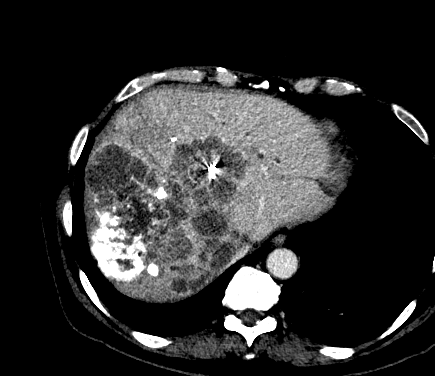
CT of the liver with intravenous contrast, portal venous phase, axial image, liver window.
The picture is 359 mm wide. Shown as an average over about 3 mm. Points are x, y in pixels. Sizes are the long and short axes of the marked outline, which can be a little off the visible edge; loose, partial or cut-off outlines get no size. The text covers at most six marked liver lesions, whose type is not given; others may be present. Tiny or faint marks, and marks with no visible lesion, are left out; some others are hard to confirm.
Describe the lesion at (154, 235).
Heterogeneous lesion in the liver, about 15.2 x 14.2 cm. A markedly hyperattenuating focus of over 500 HU lies within it.
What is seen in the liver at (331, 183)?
Hypoattenuating focal lesion in the left liver lobe. It is hypoattenuating to the liver parenchyma by about 40 HU (65 versus 105 HU).